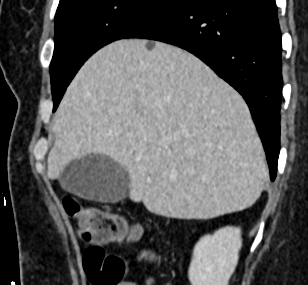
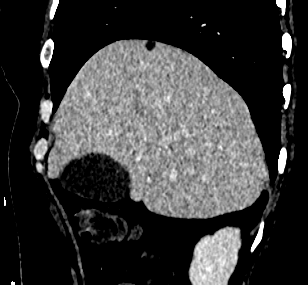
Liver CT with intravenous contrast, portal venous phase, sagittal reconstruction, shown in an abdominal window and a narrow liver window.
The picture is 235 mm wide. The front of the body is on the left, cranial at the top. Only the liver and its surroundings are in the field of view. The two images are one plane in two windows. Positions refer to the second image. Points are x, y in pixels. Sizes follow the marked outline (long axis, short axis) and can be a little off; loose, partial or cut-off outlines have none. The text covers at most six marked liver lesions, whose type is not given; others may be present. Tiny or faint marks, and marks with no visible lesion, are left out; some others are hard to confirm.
- Findings: Hypoattenuating lesion in the right lobe, about 9 by 7 mm. It is too small to characterize.
- Position: (150, 45).
- Impression: Hypoattenuating lesion in the right lobe, up to 9 mm here.